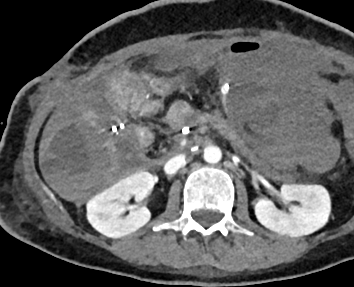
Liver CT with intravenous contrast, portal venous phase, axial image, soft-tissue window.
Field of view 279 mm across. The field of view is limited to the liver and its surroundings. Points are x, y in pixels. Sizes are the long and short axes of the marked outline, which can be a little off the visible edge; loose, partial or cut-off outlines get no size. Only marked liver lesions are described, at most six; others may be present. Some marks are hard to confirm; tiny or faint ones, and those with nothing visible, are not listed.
{"findings": "A large lesion is seen in the right hepatic lobe, abutting the liver capsule.", "appearance": "It enhances only in part, measuring from about 20 to 75 HU.", "position": "(77, 159).", "impression": "Large lesion in the right hepatic lobe on this slice."}